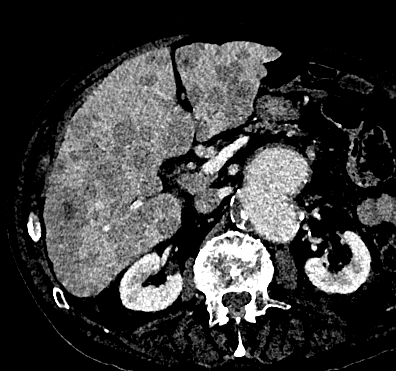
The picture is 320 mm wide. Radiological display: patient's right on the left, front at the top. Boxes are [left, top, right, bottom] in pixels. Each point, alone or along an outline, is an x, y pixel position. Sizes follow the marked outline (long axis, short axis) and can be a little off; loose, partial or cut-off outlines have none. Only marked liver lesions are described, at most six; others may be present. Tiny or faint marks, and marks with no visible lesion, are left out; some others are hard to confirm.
CT of the liver with intravenous contrast, portal venous phase, axial slice, narrow liver window (level 80, width 180 HU).
{"findings": "One marked liver lesion appears as at least six separate parts on this slice. (1a) Large hypoattenuating part mainly in the right lobe, abutting the liver capsule, at (68, 210). (1b) Large hypoattenuating part in the left hepatic lobe, at (227, 99). (1c) 2.1 x 2.0 cm slightly hypoattenuating part in the liver, within [166, 126, 190, 151]. (1d) 2.4 x 1.8 cm ovoid hypoattenuating part in the left hepatic lobe, subcapsular, within [178, 45, 201, 68]. (1e) Hypoattenuating part, in the liver, at (154, 59). (1f) 1.1 x 0.9 cm round hypoattenuating part in the liver, within [143, 72, 154, 85].", "appearance": "Part 1a is hypoattenuating to the liver parenchyma by about 20 HU (75 versus 95 HU). Its outline is notched, as when neighboring lesions touch."}